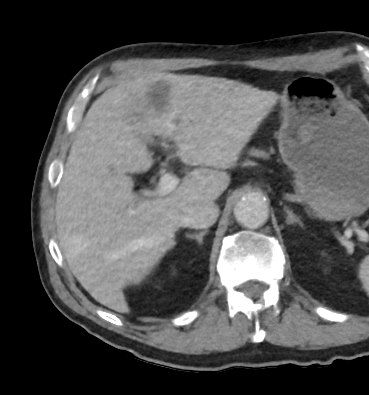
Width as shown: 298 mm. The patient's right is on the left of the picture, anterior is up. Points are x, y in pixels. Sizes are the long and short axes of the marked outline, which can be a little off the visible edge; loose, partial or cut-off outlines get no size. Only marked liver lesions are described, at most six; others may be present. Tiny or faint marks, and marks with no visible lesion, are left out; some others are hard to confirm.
Portal venous abdominal CT, transverse slice, soft-tissue window.
FINDINGS: This slice shows two marked liver lesions. (1) 45 x 24 mm hypoattenuating mass in the liver, at (156, 100). (2) Hypoattenuating focal lesion in the right hepatic lobe, at (112, 169). It is larger on the slices above. Lesion 1 is hypoattenuating to the liver parenchyma by about 45 HU (40 versus 85 HU). It is partially enhancing, ranging from about 15 to 70 HU.
Conclusion: Multiple liver lesions, up to 4.5 cm here.